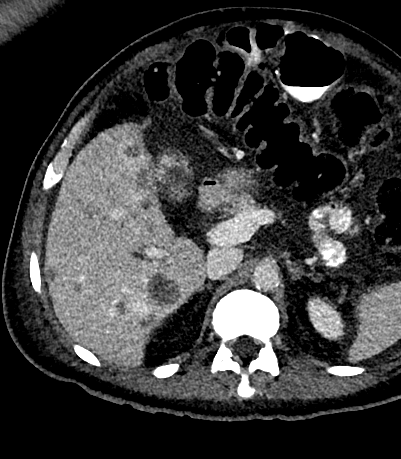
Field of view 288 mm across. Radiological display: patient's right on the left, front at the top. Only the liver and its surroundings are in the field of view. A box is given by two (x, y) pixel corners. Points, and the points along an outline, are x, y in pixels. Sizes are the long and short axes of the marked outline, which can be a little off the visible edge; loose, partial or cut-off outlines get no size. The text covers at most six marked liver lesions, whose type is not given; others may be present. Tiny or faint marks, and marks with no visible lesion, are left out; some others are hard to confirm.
Liver CT, portal venous phase, axial slice, narrow liver window (level 90, width 200 HU).
{"findings": "This slice shows at least eight marked areas, which belong to at least four liver lesions. (1a) 2.6 x 2.2 cm poorly enhancing, hypoattenuating part in the right hepatic lobe, within (147, 273)-(179, 305). (2a) Hypoattenuating part, in the liver, at (144, 179). It is larger on the slices above. (2b) Round hypoattenuating, poorly enhancing part in the liver, at (175, 174). It is larger on the slices above. (2c) Hypoattenuating part in the liver, at (134, 151). This slice passes near its lower end. (2d) Hypoattenuating part, in the liver, at (147, 203). This slice passes near its lower end. (3) Hypoattenuating focal lesion, 0.7 cm, in the right hepatic lobe, within (47, 270)-(55, 278).", "appearance": "Part 1a is hypoattenuating to the liver parenchyma by about 55 HU (55 versus 110 HU).", "impression": "Multiple liver lesions. All are hypoattenuating to the liver."}